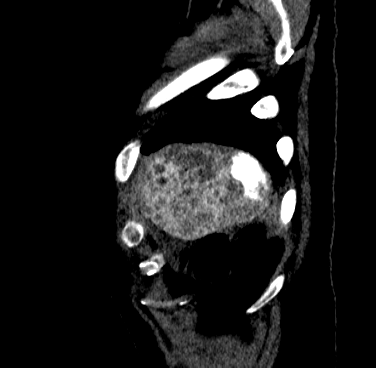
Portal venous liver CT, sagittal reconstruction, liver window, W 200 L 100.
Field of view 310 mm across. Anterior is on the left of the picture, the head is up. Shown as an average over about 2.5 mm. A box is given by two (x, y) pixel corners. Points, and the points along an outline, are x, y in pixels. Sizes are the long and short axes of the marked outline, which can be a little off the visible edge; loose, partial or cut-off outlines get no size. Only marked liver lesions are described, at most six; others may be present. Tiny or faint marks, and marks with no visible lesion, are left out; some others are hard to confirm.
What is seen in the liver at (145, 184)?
Faintly hypoattenuating lesion in the right hepatic lobe. Its attenuation is about 90 HU; the adjacent liver is about 105 HU.
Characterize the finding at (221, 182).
Large lobulated mass in the right liver lobe, abutting the liver capsule. Its attenuation is heterogeneous. It may consist of adjoining lesions. It contains markedly hyperattenuating material (over 500 HU) at (244, 168).